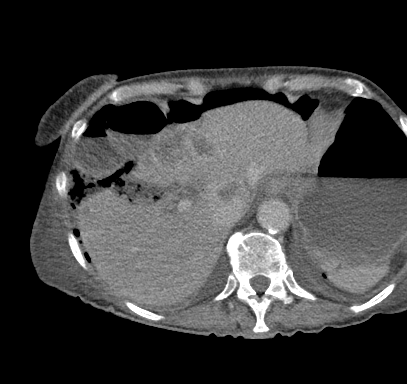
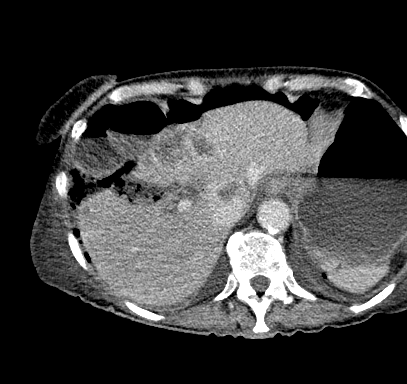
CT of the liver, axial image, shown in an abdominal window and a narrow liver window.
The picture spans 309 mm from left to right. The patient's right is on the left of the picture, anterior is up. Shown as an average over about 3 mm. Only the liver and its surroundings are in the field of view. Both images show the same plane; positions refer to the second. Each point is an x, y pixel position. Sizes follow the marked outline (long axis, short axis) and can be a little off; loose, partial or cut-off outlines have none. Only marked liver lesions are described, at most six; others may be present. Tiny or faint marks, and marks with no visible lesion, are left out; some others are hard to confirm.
- Findings: This slice shows three marked areas, which belong to two liver lesions. (1a) Hypoattenuating part, 28 by 22 mm, in the liver, at (167, 148). (1b) 18 by 13 mm oval hypoattenuating part in the liver, at (200, 145). (2) Oval hypoattenuating lesion, 17 by 12 mm, in the liver, at (226, 192).
- Appearance: Part 1a is hypoattenuating to the liver parenchyma by about 25 HU (45 versus 70 HU).
- Impression: Multiple liver lesions, up to 2.8 cm here. All are hypoattenuating to the liver.